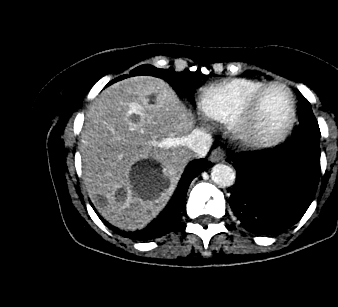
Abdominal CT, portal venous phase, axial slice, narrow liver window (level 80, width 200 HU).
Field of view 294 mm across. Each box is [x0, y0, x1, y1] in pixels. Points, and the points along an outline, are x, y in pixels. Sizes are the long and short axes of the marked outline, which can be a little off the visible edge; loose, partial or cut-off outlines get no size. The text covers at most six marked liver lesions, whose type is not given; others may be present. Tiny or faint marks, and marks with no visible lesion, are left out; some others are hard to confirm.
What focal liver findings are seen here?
Five marked liver lesions are seen on this slice. (1) 3.8 x 3.6 cm rounded hypoattenuating, poorly enhancing mass mainly in the right lobe, outline 145,158 152,158 158,161 161,164 163,171 168,177 170,182 169,186 158,197 154,199 145,200 136,196 131,191 129,184 129,172 131,166 135,162. (2) 1.4 x 1.2 cm rounded poorly enhancing, hypoattenuating lesion in the right hepatic lobe, posteriorly, outline 119,188 124,188 127,190 126,199 123,202 117,202 114,199 114,194 116,190. (3) 1.3 x 1.0 cm hypoattenuating, poorly enhancing lesion in the right lobe, toward the back, subcapsular, outline 97,195 104,196 107,199 108,203 102,207 98,206 94,201. (4) Poorly enhancing, hypoattenuating lesion, 1.0 x 0.9 cm, in the liver, outline 152,93 156,95 155,103 149,103 147,98 148,95. (5) Poorly enhancing, hypoattenuating lesion, in the right hepatic lobe, toward the front, at (135, 118).
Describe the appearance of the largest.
Lesion 1 measures about 35 HU against about 90 HU in the liver around it.